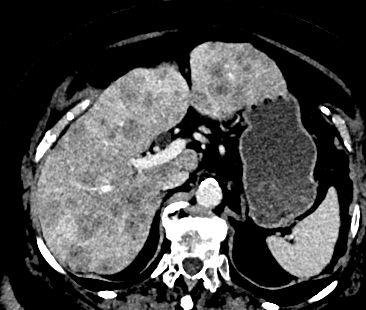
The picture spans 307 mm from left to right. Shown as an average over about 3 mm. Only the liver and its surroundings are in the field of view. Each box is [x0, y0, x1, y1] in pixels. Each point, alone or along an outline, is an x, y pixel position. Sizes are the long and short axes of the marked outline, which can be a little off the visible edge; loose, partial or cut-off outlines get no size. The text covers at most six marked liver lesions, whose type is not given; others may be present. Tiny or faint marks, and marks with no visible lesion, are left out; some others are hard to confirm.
Portal venous CT of the liver, axial image, liver window.
This slice shows at least 11 marked areas, which belong to at least four liver lesions. (1a) Large hypoattenuating part, mostly in the right hepatic lobe, at (131, 213). (1b) Slightly hypoattenuating part, in the left liver lobe, at (247, 83). (1c) Large mildly hypoattenuating part, mostly in the left hepatic lobe, at (166, 110). (1d) 26 by 22 mm hypoattenuating part in the right hepatic lobe, posteriorly, outline 75,243 85,245 92,250 92,261 90,266 86,270 78,270 74,268 68,260 67,256 68,246 70,244. (1e) Ovoid hypoattenuating part, 30 by 18 mm, in the liver, outline 128,119 133,119 140,125 140,132 136,138 127,139 122,137 117,137 114,139 110,139 107,137 107,128 121,125. (1f) Faintly hypoattenuating part in the right hepatic lobe, posteriorly, abutting the liver capsule, at (113, 263). Part 1a is hypoattenuating to the liver parenchyma by about 20 HU (75 versus 95 HU). It could be a cluster of lesions or two adjacent lesions that have merged.